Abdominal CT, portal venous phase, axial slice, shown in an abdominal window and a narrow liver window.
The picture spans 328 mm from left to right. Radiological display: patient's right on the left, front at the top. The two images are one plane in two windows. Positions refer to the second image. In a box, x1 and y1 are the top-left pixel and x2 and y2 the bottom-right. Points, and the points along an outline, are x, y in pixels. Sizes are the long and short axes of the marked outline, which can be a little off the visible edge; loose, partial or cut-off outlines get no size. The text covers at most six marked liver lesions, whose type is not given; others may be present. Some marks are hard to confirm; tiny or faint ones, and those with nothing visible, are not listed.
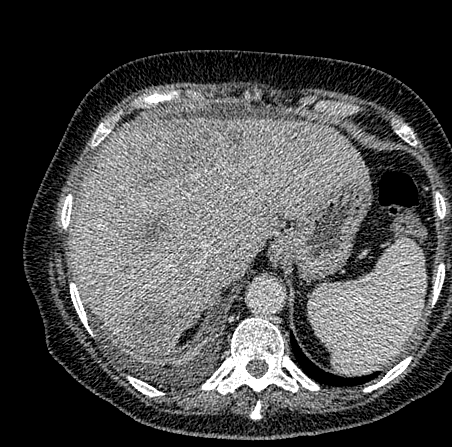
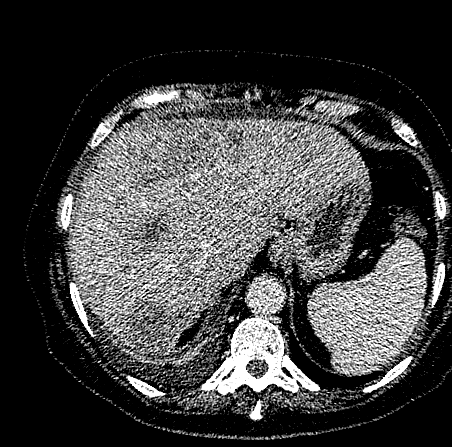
- Findings: This slice shows five marked areas, which belong to three liver lesions. (1) Hypoattenuating mass lesion mostly in the right hepatic lobe, at (150, 233). (2a) Faintly hypoattenuating part in the liver, at (180, 151). (3) Hypoattenuating lesion, in the right hepatic lobe, posteriorly, at (147, 315). (2b) Mildly hypoattenuating part in the liver, at (149, 175). (2c) Oval poorly enhancing, hypoattenuating part, 1.3 x 1.0 cm, in the left lobe, outline 228,132 241,133 243,136 242,142 238,145 234,144 227,135.
- Appearance: Lesion 1's attenuation is about 65 HU; the adjacent liver is about 90 HU.
- Impression: Multiple liver lesions in both lobes. All are hypoattenuating to the liver.